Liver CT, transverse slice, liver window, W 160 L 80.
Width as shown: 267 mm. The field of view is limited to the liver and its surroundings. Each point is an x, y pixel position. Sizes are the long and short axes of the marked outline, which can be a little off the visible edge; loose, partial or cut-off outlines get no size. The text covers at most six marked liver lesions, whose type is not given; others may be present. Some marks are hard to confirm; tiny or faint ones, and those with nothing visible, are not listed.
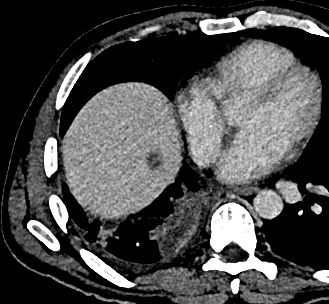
Findings: This slice shows a hypoattenuating lesion in the right hepatic lobe, about 15 x 14 mm. Its attenuation is about 50 HU; the adjacent liver is about 90 HU.
Summary: Hypoattenuating lesion in the right hepatic lobe, up to 1.5 cm here.